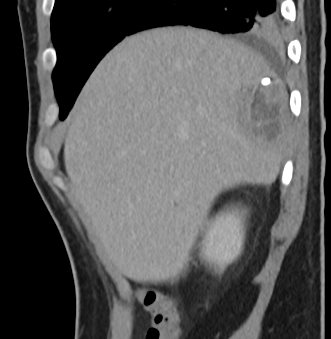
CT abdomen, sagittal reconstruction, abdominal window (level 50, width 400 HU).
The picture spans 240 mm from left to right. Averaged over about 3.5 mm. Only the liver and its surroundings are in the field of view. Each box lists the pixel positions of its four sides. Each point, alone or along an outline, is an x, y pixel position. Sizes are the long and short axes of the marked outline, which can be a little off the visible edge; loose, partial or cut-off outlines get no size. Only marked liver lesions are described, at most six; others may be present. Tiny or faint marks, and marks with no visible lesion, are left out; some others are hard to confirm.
Description: Two marked liver lesions are seen on this plane. (1) 48 by 38 mm hypoattenuating lesion in the right lobe, toward the back, within left=233, top=84, right=283, bottom=147. (2) 4 mm hypoattenuating lesion in the right lobe, within left=174, top=201, right=177, bottom=206. At this size, lesion 2 is too small to characterize. Lesion 1 is hypoattenuating to the liver parenchyma by about 30 HU (50 versus 80 HU). Its attenuation is heterogeneous, from about 20 to 70 HU.
Impression: Multiple liver lesions in the right lobe, up to 4.8 cm here.